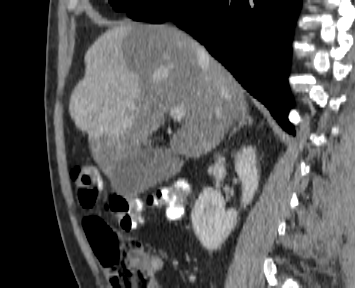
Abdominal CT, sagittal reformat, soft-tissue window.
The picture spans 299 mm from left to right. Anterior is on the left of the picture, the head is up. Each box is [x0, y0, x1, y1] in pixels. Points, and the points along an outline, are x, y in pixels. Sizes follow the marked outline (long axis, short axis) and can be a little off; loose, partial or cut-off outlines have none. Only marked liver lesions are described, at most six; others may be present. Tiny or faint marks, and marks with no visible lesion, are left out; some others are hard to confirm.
- Findings: This plane shows two marked liver lesions. (1) Mass, in the left hepatic lobe, subcapsular, at (109, 102). (2) Lesion in the left lobe, at (141, 46).
- Impression: Two liver lesions in the left lobe on this plane.